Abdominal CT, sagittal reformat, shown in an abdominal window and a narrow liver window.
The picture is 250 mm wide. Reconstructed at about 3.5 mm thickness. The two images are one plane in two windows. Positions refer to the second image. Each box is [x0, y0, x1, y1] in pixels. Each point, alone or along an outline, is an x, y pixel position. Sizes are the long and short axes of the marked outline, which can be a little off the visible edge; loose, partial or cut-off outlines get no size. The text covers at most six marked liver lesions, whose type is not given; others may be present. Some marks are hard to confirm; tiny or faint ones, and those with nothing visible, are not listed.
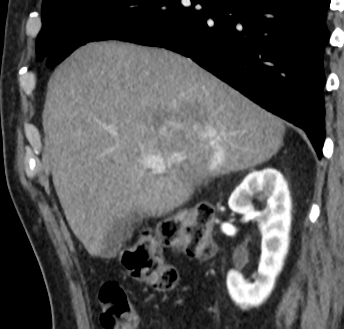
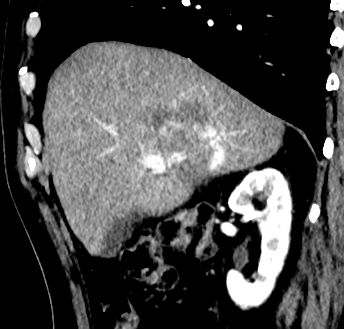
FINDINGS: One marked liver lesion appears as three separate parts on this plane. (1a) Hypoattenuating part, mostly in the right hepatic lobe, at (194, 112). (1b) Lobulated mildly hypoattenuating part, in the liver, at (178, 140). (1c) Mildly hypoattenuating part in the liver, at (186, 169). Part 1a is hypoattenuating to the liver parenchyma by about 30 HU (45 versus 75 HU). Its outline is notched, as when neighboring lesions touch.